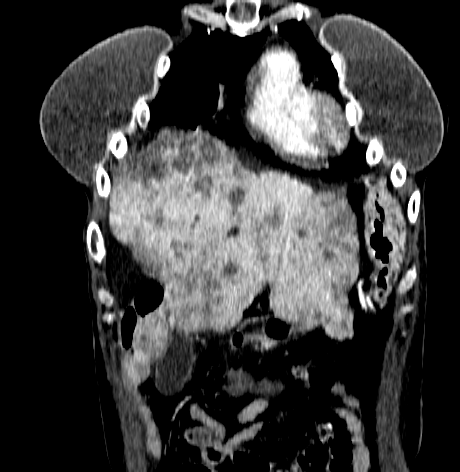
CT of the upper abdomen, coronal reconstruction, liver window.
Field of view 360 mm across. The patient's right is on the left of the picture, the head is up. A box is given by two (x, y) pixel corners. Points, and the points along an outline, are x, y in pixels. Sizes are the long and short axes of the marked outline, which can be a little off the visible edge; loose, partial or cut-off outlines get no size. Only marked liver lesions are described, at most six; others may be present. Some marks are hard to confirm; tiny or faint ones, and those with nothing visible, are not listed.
There are at least 15 marked areas on this plane; they are parts of at least six liver lesions. (1a) Hypoattenuating part in the liver, 78 by 49 mm overall, outline (178, 130) (213, 140) (220, 148) (220, 160) (213, 165) (205, 165) (203, 169) (210, 176) (209, 191) (196, 191) (190, 173) (172, 170) (164, 178) (152, 181) (156, 193) (148, 198) (143, 181) (131, 180) (125, 175) (127, 163) (150, 140) (160, 135) (172, 135). (1b) Mildly hypoattenuating part in the liver, at (197, 291). (2a) Mildly hypoattenuating part, in the left liver lobe, at (341, 226). This plane passes near its edge. (1c) Hypoattenuating part, in the right liver lobe, at (148, 256). (1d) Heterogeneous part, in the right hepatic lobe, at (148, 344). (3a) Hypoattenuating part, in the left hepatic lobe, at (235, 196). Part 1a is hypoattenuating to the liver parenchyma by about 40 HU (70 versus 110 HU). It may consist of adjoining lesions.